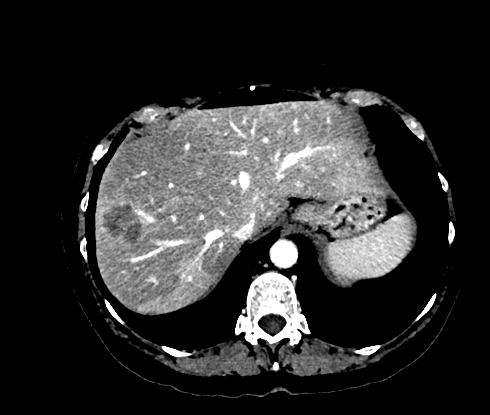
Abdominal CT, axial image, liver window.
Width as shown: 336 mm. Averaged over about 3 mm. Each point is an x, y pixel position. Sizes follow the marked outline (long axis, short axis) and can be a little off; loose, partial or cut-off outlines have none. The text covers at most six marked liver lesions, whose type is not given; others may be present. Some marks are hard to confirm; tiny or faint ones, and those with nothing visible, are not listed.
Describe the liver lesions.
There is a hypoattenuating focal lesion in the right lobe, measuring about 2.9 x 2.3 cm.
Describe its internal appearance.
Its attenuation is about 65 HU; the adjacent liver is about 95 HU.